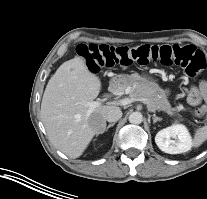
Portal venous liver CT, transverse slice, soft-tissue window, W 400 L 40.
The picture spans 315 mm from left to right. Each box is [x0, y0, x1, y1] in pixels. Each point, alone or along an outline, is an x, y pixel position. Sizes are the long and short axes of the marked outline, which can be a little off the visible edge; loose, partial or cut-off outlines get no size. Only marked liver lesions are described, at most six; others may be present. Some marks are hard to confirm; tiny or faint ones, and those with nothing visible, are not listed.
{"findings": "This slice shows two marked liver lesions. (1) Hypoattenuating mass lesion, 3.3 x 2.7 cm, in the right lobe, within [88, 112, 104, 132]. (2) Hypoattenuating focal lesion, in the right lobe, toward the front, at (71, 69).", "appearance": "Lesion 1 measures about 70 HU against about 110 HU in the liver around it.", "impression": "Multiple liver lesions in the right lobe, up to 3.3 cm here."}